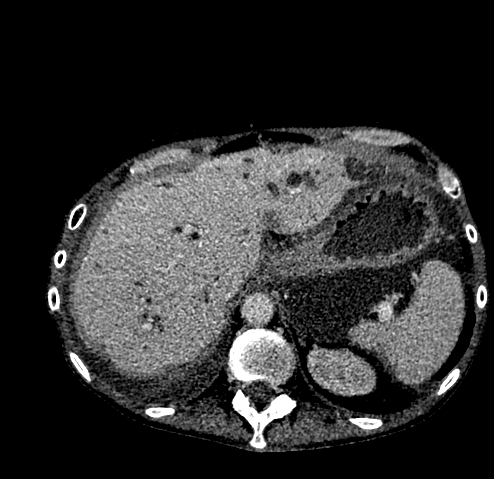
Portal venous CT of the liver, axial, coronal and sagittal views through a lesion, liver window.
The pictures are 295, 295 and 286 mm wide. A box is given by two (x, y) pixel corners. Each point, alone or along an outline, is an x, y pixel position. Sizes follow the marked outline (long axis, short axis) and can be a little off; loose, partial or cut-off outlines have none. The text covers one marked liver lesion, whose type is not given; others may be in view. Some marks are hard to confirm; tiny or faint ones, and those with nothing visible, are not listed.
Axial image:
A poorly enhancing, hypoattenuating lesion is seen in the left lobe. It measures about 35 HU against about 80 HU in the liver around it. It lies at (359, 169).
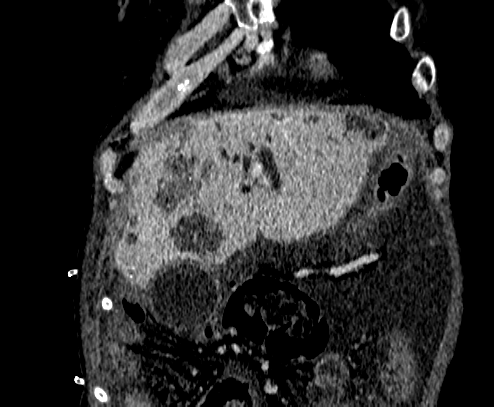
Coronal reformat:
2.4 x 1.4 cm. Position: (344, 110)-(381, 138).
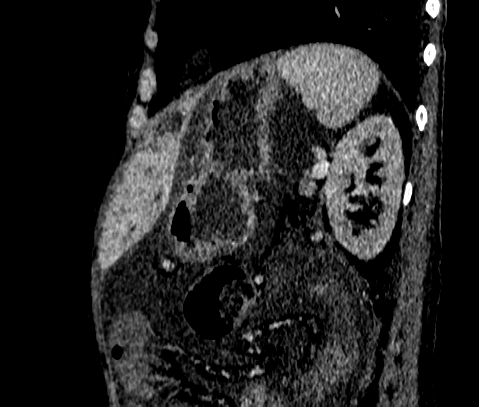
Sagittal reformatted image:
1.9 x 1.4 cm. Its bounding box is (155, 110)-(183, 135).
Summary: Poorly enhancing, hypoattenuating lesion in the left lobe.